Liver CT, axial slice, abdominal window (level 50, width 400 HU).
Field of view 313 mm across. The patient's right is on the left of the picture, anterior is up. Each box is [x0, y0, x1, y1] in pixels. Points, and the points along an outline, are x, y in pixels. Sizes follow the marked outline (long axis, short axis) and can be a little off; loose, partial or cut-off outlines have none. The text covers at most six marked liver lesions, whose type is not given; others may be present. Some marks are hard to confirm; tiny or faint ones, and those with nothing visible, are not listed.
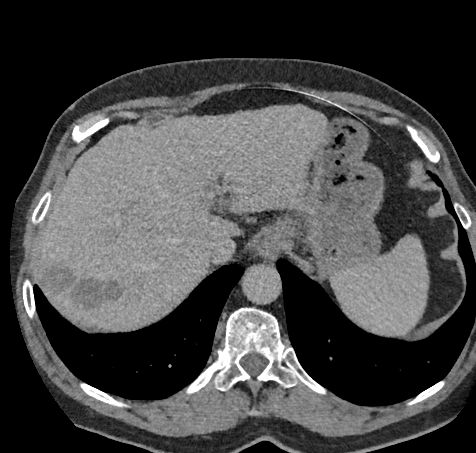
Description: This slice shows two marked liver lesions. (1) Lobulated hypoattenuating mass lesion in the right lobe, posteriorly, 5.5 x 2.2 cm overall, outline 52,263 64,264 72,270 75,278 78,280 85,278 115,280 121,287 122,292 115,300 108,301 99,307 93,309 79,308 72,302 68,291 52,293 43,286 41,282 43,270. (2) Hypoattenuating lesion in the right hepatic lobe, at (112, 237). It is larger on the slices below. Lesion 1's attenuation is about 50 HU; the adjacent liver is about 85 HU. It may consist of adjoining lesions.
IMPRESSION: Multiple liver lesions in the right lobe, up to 5.5 cm here.